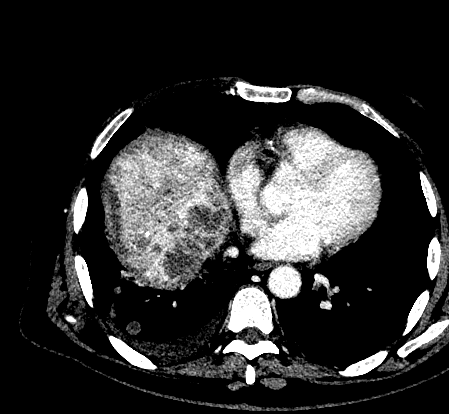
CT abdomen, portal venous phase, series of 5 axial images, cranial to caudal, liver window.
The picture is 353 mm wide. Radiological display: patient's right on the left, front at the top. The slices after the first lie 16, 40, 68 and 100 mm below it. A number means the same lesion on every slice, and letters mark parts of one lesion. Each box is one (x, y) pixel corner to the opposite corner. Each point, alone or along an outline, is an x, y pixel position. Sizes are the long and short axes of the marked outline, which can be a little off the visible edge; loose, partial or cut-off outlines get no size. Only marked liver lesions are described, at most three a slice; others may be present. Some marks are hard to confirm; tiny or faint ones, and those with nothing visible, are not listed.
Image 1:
This slice shows two marked areas that join into one lesion outside it. (1a) Large heterogeneous part, mainly in the right lobe, at (162, 234). (1b) Hypoattenuating part, in the right hepatic lobe, at (116, 171). Part 1a's attenuation is heterogeneous, from about 45 to 125 HU. It contains markedly hyperattenuating material (over 500 HU) at (147, 233).
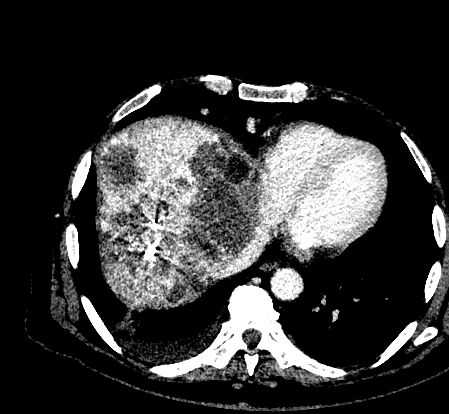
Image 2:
One marked liver lesion appears as three separate parts on this slice. (1a) Large lobulated hypoattenuating part in the liver, subcapsular, at (152, 255). (1b) Poorly enhancing, hypoattenuating part, 39 by 38 mm, in the right liver lobe, within (97, 144) to (142, 190). (1c) 10 by 8 mm poorly enhancing, hypoattenuating part in the liver, within (177, 177) to (188, 186). Part 1a measures about 70 HU against about 115 HU in the liver around it. It is heterogeneous, ranging from about 25 to 130 HU.
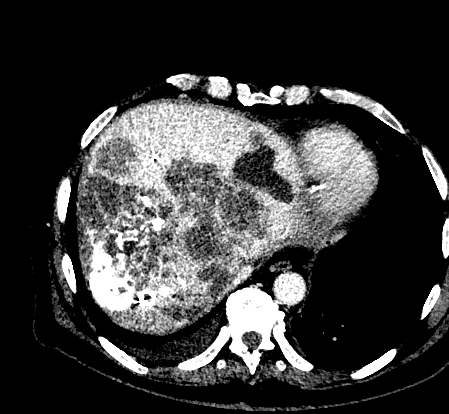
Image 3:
(1) A heterogeneous lesion is seen in the liver, abutting the liver capsule; it measures about 189 by 142 mm overall on this slice. Its outline is notched, as when neighboring lesions touch. It contains markedly hyperattenuating material (over 500 HU) at (100, 287). Position: (78, 131) to (292, 335).
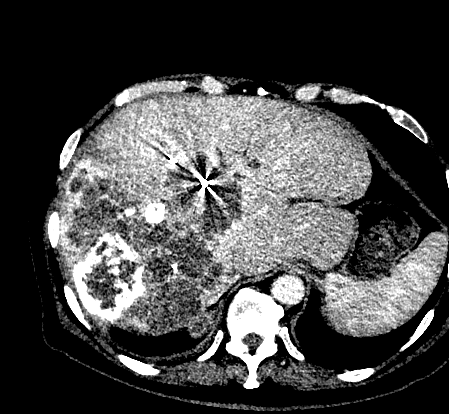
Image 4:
(1) This slice shows a lobulated heterogeneous mass mainly in the right lobe, about 152 by 148 mm overall. Its outline is notched, as when neighboring lesions touch. A markedly hyperattenuating focus of over 500 HU lies within it at (93, 306). Its bounding box is (67, 156) to (241, 334).
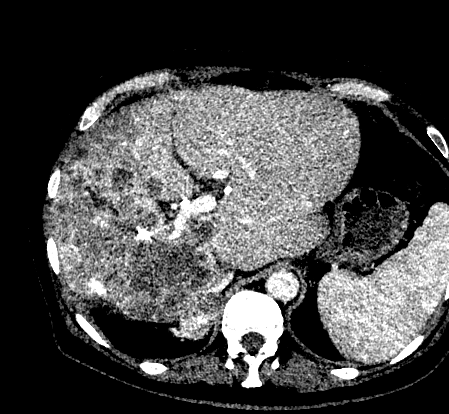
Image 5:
One marked liver lesion appears as two separate parts on this slice. (1a) Large lobulated heterogeneous part, mainly in the right lobe, at (116, 250). (1b) Rounded hypoattenuating part, 14 by 12 mm, in the liver, within (145, 178) to (160, 195). Part 1a is heterogeneous, ranging from about 35 to 125 HU. It could be a cluster of lesions or two adjacent lesions that have merged.
Summary: Marked liver lesions in the right lobe; areas that are separate on one slice join above or below it.